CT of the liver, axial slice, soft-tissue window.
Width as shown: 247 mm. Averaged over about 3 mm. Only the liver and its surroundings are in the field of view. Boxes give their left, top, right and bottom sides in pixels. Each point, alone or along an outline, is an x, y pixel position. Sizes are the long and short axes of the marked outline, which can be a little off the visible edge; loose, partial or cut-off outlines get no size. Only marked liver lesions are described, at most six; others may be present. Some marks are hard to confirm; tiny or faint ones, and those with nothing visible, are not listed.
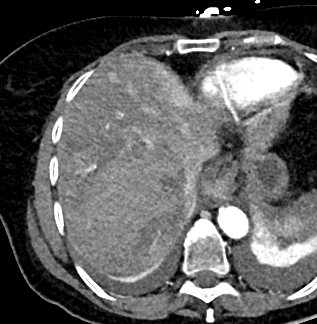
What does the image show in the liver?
There is a large heterogeneous lesion mainly in the right lobe.
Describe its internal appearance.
Its attenuation is heterogeneous, from about 35 to 95 HU.
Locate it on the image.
Location on the image: (121, 197).